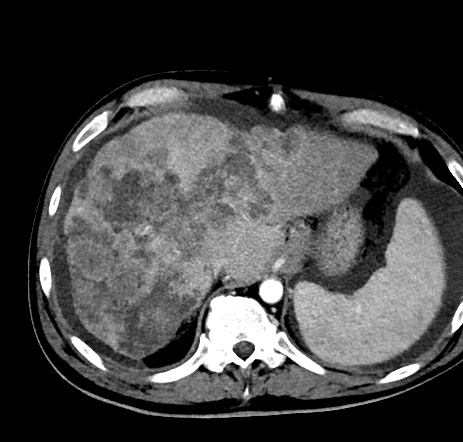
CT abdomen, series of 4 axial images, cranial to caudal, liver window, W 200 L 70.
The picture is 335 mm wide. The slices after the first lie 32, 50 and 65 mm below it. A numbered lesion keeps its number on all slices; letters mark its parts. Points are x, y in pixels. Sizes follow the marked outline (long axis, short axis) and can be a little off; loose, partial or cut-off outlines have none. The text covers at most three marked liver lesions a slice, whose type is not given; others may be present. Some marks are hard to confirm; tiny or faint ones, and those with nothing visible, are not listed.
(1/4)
There are three marked areas on this slice; they are parts of two liver lesions. (1a) Large hypoattenuating part, in the liver, at (115, 300). (1b) Slightly hypoattenuating part, in the left lobe, at (287, 143). (2) Rounded hypoattenuating lesion, 1.0 x 0.8 cm, in the right hepatic lobe, at (83, 190). Part 1a measures about 55 HU against about 85 HU in the liver around it. Its outline is notched, as when neighboring lesions touch.
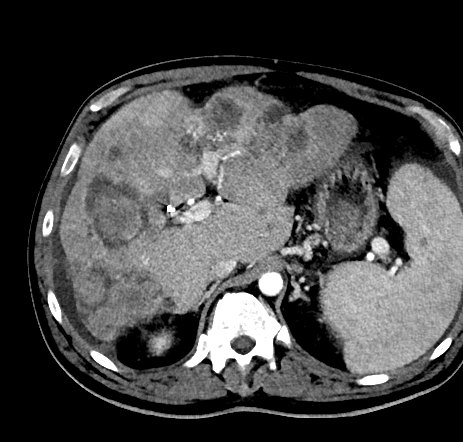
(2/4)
There are at least six marked areas on this slice; they are parts of at least three liver lesions. (1a) Large mildly hypoattenuating part, in the right hepatic lobe, at (104, 295). (1b) Large lobulated hypoattenuating part, mainly in the right lobe, at (117, 213). (1c) Mildly hypoattenuating part in the left liver lobe, at (280, 138). Part 1a measures about 65 HU against about 80 HU in the liver around it.
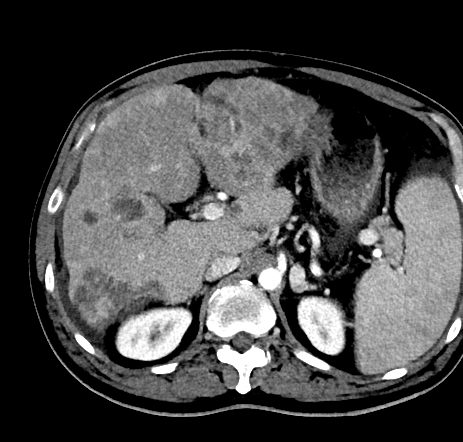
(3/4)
There are at least six marked areas on this slice; they are parts of at least three liver lesions. (1a) Large hypoattenuating part in the right hepatic lobe, at (96, 284). This slice passes near its lower end. (3) Heterogeneous mass, in the left hepatic lobe, at (221, 125). (1b) Rounded hypoattenuating part, in the right lobe, at (127, 208). This slice passes near its lower end. Part 1a's attenuation is about 55 HU; the adjacent liver is about 85 HU. It could be a cluster of lesions or two adjacent lesions that have merged.
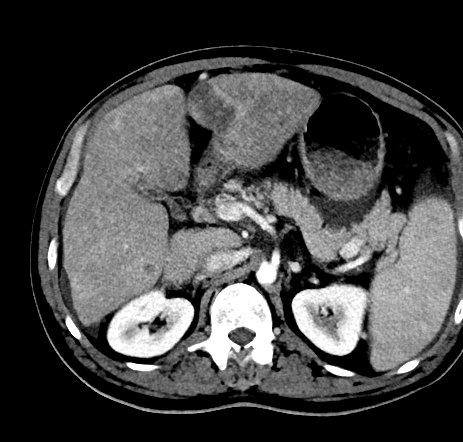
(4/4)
At least two marked liver lesions are seen on this slice. (3) Oval hypoattenuating lesion, 4.0 x 2.5 cm, in the left liver lobe, at (215, 113). (4) Hypoattenuating lesion, 0.8 cm, in the right liver lobe, at (148, 268). At this size, lesion 4 is too small to characterize. Lesion 3's attenuation is about 40 HU; the adjacent liver is about 70 HU.
Conclusion: Six marked liver lesions are seen on these slices in both lobes.